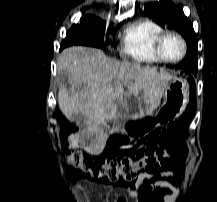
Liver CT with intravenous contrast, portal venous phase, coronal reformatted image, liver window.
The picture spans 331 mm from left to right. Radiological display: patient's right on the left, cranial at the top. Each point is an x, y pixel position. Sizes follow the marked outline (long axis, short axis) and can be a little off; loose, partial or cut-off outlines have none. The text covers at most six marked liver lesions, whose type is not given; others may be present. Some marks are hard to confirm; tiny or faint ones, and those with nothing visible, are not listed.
This plane shows four marked liver lesions. (1) Large hypoattenuating lesion, mainly in the left lobe, at (128, 105). (2) Lobulated hypoattenuating lesion, mainly in the right lobe, at (66, 80). (3) Hypoattenuating lesion, in the left lobe, at (142, 65). (4) 7 mm hypoattenuating lesion in the left liver lobe, at (158, 69). Lesion 4 is too small to characterize. Lesion 1 measures about 65 HU against about 90 HU in the liver around it. It may consist of adjoining lesions.